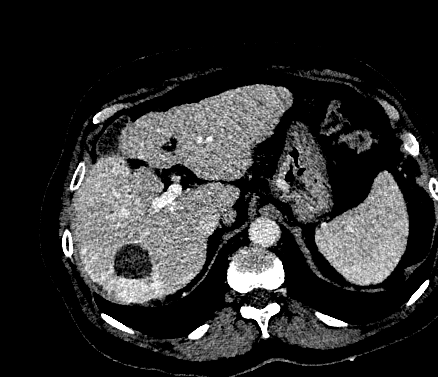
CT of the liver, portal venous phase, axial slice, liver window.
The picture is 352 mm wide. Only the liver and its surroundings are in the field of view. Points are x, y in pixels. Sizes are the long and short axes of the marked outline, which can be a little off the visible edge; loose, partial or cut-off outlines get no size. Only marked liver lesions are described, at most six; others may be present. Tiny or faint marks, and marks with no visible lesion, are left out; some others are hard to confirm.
FINDINGS: A round hypoattenuating mass is seen in the right liver lobe, posteriorly; it measures about 32 x 29 mm on this slice. It measures about 25 HU against about 115 HU in the liver around it. Its margin is well defined.
Impression: Round hypoattenuating mass in the right liver lobe, 3.2 cm on this slice.